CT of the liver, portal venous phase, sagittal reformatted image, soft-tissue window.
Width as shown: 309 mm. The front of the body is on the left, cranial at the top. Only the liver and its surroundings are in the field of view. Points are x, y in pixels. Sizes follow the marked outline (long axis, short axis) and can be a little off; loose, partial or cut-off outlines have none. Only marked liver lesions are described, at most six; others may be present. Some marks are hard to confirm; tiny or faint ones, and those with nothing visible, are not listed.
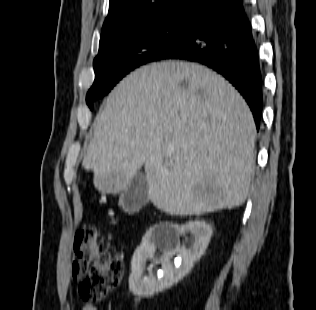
- Findings: Five focal liver lesions are marked on this plane. (1) Rounded hypoattenuating mass, 33 by 28 mm, in the right hepatic lobe, at (207, 191). (2) Lobulated hypoattenuating mass lesion in the right lobe, subcapsular, at (111, 181). (3) Hypoattenuating lesion, 16 by 13 mm, in the right hepatic lobe, at (203, 94). (4) 13 by 12 mm rounded hypoattenuating lesion in the right lobe, at (184, 85). (5) Ovoid hypoattenuating, poorly enhancing lesion, 10 by 7 mm, in the right hepatic lobe, at (208, 119).
- Appearance: Lesion 1 measures about 65 HU against about 90 HU in the liver around it.
- Impression: Multiple liver lesions in the right lobe. All are hypoattenuating to the liver.